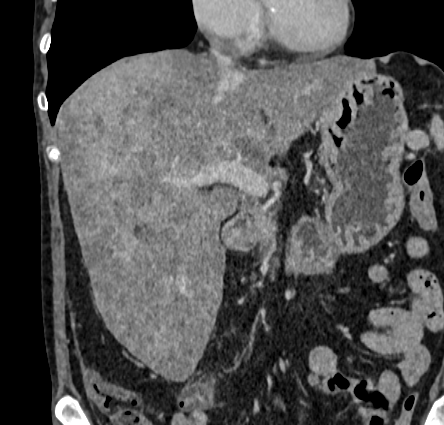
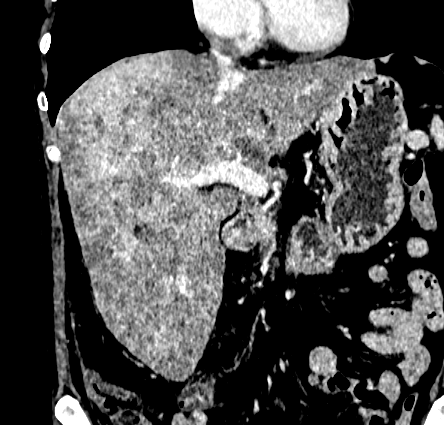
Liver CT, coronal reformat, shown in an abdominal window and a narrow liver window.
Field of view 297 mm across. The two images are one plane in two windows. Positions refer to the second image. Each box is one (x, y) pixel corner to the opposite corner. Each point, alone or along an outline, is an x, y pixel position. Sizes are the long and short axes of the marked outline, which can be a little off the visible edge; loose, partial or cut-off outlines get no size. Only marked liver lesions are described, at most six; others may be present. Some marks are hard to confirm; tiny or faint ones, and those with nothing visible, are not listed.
This plane shows at least six marked areas, which belong to at least three liver lesions. (1a) Large faintly hypoattenuating part, mainly in the right lobe, subcapsular, at (143, 190). (2) Large slightly hypoattenuating lesion, in the liver, at (158, 103). (1b) Lobulated hypoattenuating part, in the liver, at (165, 222). (3) Faintly hypoattenuating focal lesion in the liver, subcapsular, at (208, 262). (1c) Hypoattenuating part, in the right liver lobe, at (72, 158). (1d) 1.6 x 1.0 cm oval hypoattenuating part in the left liver lobe, within (235, 138) to (255, 156). Part 1a is hypoattenuating to the liver parenchyma by about 15 HU (50 versus 65 HU). It could be a cluster of lesions or two adjacent lesions that have merged.